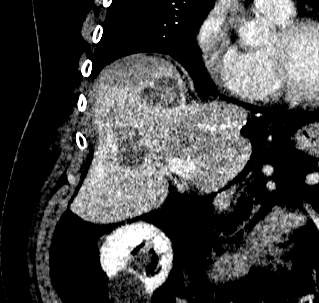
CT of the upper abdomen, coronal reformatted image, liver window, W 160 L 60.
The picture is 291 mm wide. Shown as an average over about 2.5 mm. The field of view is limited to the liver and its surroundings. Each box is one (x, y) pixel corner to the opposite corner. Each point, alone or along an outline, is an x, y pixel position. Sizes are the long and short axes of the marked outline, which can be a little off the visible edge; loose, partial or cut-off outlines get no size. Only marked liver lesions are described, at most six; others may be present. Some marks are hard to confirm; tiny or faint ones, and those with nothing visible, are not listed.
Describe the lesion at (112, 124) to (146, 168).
Hypoattenuating lesion in the right liver lobe, about 45 x 29 mm. It measures about 45 HU against about 85 HU in the liver around it.
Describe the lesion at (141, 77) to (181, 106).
Oval hypoattenuating lesion mostly in the right hepatic lobe, about 38 x 28 mm. It is hypoattenuating to the liver parenchyma by about 35 HU (45 versus 80 HU).